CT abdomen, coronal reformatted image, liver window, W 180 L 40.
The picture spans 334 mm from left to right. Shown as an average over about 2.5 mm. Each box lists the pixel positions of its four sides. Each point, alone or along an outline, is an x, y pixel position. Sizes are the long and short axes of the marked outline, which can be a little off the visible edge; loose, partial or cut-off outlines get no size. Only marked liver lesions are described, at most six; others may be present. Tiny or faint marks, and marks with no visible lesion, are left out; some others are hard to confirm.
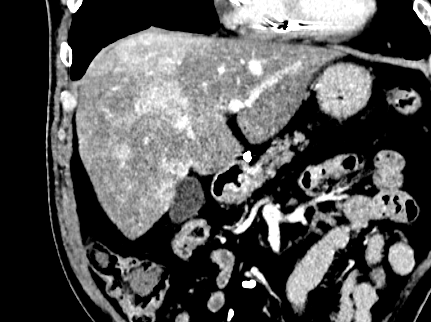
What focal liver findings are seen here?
Heterogeneous lesion in the left liver lobe.
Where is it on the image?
Position: (199, 75).